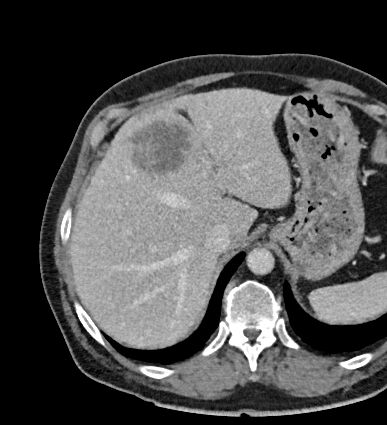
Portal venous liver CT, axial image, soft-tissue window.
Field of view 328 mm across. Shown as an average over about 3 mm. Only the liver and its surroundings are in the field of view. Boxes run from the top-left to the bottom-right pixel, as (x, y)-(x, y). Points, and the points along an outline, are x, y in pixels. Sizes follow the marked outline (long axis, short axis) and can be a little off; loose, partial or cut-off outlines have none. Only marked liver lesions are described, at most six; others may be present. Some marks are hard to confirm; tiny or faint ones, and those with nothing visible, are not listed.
Findings: A hypoattenuating, poorly enhancing mass lesion is seen in the liver; it measures about 5.6 x 4.6 cm on this slice. It measures about 45 HU against about 105 HU in the liver around it. It lies within (129, 120)-(192, 174).
Conclusion: Hypoattenuating, poorly enhancing mass lesion in the liver, 5.6 cm on this slice.